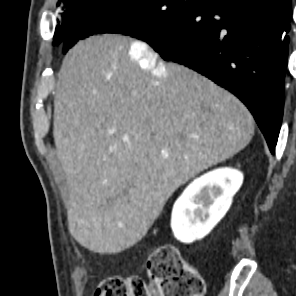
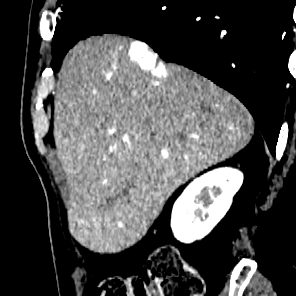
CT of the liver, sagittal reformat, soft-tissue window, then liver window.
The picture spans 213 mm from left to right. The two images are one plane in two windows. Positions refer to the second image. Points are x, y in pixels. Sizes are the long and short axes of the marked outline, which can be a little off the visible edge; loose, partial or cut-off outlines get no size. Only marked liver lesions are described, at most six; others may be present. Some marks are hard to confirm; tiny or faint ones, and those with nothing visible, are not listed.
Hyperattenuating mass in the right liver lobe, about 3.4 x 1.4 cm overall. Its attenuation is about 195 HU; the adjacent liver is about 75 HU. It is heterogeneous. It could be a cluster of lesions or two adjacent lesions that have merged.